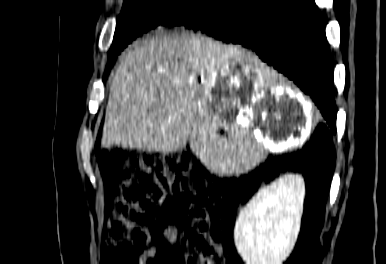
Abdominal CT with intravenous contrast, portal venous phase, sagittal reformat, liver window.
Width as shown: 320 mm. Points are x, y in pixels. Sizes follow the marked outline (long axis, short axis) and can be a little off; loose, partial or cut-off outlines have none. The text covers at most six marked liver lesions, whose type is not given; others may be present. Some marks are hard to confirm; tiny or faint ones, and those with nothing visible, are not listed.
- Findings: This plane shows a large lobulated heterogeneous mass in the right liver lobe.
- Appearance: It could be a cluster of lesions or two adjacent lesions that have merged.
- Position: (252, 96).
- Impression: Large lobulated heterogeneous mass in the right liver lobe on this plane.